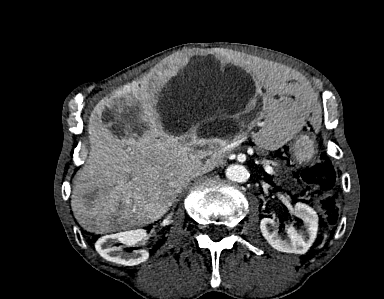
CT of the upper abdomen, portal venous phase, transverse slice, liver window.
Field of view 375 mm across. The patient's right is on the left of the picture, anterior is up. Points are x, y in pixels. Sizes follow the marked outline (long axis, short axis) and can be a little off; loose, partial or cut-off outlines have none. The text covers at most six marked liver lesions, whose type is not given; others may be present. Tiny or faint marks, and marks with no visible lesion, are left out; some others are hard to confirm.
{"findings": "This slice shows at least three marked liver lesions. (1) Hypoattenuating mass lesion, 114 by 91 mm, mostly in the left hepatic lobe, at (202, 93). (2) Hypoattenuating lesion, 50 by 45 mm, mainly in the right lobe, at (124, 116). (3) Hypoattenuating lesion, in the right lobe, at (91, 198).", "appearance": "Lesion 1 measures about 35 HU against about 95 HU in the liver around it. It is partially enhancing, ranging from about 25 to 95 HU.", "impression": "Multiple liver lesions in both lobes, up to 11.4 cm here. All are hypoattenuating to the liver."}